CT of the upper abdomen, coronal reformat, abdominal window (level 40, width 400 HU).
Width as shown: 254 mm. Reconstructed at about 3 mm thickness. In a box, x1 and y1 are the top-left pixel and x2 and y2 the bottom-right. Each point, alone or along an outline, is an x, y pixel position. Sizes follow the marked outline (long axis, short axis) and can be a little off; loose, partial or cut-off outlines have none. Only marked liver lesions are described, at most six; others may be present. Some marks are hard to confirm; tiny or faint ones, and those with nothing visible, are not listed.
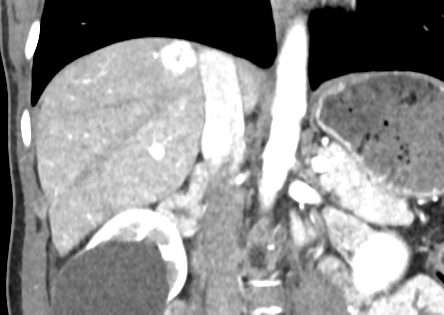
Description: There is a round markedly hyperattenuating lesion mainly in the right lobe, subcapsular, measuring about 2.2 x 2.1 cm. Its attenuation is heterogeneous. Outline: 172,40 187,40 194,49 196,64 188,67 184,74 170,74 170,71 166,69 165,65 161,64 160,49 169,44.
Impression: Round markedly hyperattenuating lesion mainly in the right lobe, up to 2.2 cm here.